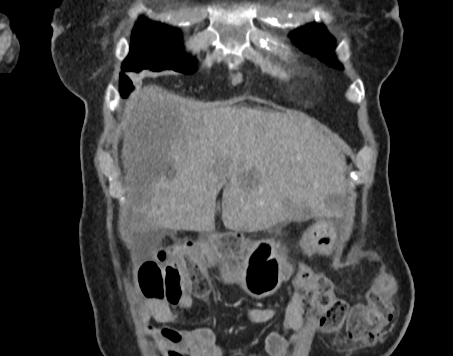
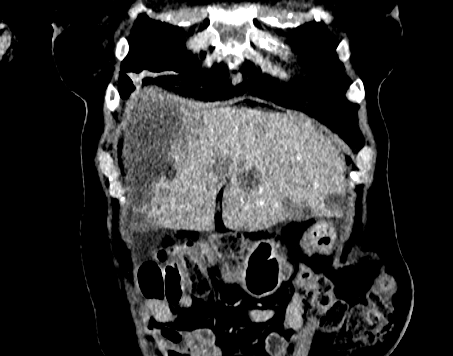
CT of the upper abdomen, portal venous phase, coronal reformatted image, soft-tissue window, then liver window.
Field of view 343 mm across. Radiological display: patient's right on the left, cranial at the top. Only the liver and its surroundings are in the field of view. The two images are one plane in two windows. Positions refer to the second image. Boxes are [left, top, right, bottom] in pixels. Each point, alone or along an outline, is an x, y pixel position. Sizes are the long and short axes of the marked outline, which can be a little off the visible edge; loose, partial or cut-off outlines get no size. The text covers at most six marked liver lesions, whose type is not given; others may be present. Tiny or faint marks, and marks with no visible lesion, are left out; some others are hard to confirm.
FINDINGS: At least five marked liver lesions are seen on this plane. (1) Poorly enhancing, hypoattenuating mass, 8.5 x 4.9 cm, in the liver, within [123, 94, 186, 204]. (2) 2.0 x 1.8 cm hypoattenuating, poorly enhancing lesion in the left lobe, within [236, 168, 261, 192]. (3) 2.4 x 1.4 cm oval hypoattenuating focal lesion in the left liver lobe, subcapsular, within [282, 198, 311, 219]. (4) 1.6 x 1.4 cm hypoattenuating, poorly enhancing focal lesion in the left liver lobe, within [325, 193, 345, 210]. (5) Hypoattenuating lesion, 1.6 x 1.3 cm, in the left lobe, within [212, 156, 230, 175]. Lesion 1 measures about 40 HU against about 70 HU in the liver around it.
Conclusion: Multiple liver lesions, up to 8.5 cm here. All are hypoattenuating to the liver.